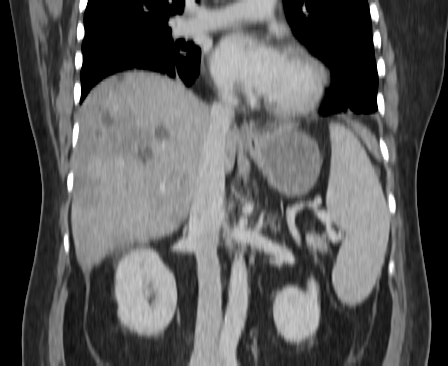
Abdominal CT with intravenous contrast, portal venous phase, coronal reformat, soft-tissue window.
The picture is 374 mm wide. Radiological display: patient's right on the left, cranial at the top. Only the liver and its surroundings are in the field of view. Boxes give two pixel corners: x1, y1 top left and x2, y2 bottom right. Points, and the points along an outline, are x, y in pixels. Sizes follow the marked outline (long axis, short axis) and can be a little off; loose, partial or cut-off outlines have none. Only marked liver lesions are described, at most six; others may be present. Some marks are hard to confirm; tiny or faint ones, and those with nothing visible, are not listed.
Description: There are four marked areas on this plane; they are parts of two liver lesions. (1a) Hypoattenuating part in the right liver lobe, at (133, 141). (1b) Hypoattenuating part, in the right hepatic lobe, at (85, 190). (1c) Hypoattenuating part, in the right liver lobe, at (106, 121). (2) 0.8 cm hypoattenuating lesion in the right lobe, subcapsular, outline 116,75 123,75 124,80 122,81 122,83 117,83 117,81 115,80. At this size, lesion 2 is too small to characterize. Part 1a's attenuation is about 50 HU; the adjacent liver is about 80 HU. It is partially enhancing, ranging from about 15 to 70 HU. Its outline is notched, as when neighboring lesions touch.
Conclusion: Multiple liver lesions in the right lobe. All are hypoattenuating to the liver.